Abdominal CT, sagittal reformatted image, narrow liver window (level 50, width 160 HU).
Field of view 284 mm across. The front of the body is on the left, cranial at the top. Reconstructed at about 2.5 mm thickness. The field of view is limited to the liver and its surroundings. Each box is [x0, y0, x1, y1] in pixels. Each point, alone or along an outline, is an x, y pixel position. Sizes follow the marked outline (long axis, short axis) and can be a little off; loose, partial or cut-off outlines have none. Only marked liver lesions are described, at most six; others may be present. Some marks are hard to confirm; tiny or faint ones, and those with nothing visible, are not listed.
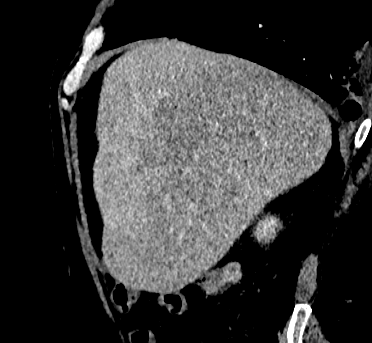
Findings: Hypoattenuating lesion in the right lobe. This plane passes near its edge. It measures about 45 HU against about 65 HU in the liver around it. Position: (148, 161).
Summary: Hypoattenuating lesion in the right lobe on this plane.